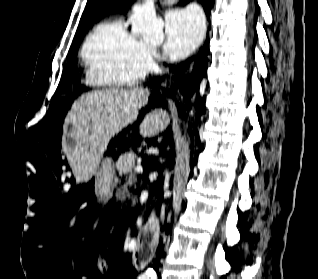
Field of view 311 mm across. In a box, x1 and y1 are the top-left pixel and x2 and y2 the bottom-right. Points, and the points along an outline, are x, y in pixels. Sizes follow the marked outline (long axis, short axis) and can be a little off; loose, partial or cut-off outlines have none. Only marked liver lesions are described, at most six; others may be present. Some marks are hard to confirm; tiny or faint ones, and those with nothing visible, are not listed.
Portal venous liver CT, sagittal reformat, liver window, W 160 L 60.
- Findings: Faintly hypoattenuating mass in the left liver lobe.
- Appearance: It measures about 65 HU against about 80 HU in the liver around it. Its outline is notched, as when neighboring lesions touch.
- Position: (72, 138).
- Impression: Faintly hypoattenuating mass in the left liver lobe on this plane.